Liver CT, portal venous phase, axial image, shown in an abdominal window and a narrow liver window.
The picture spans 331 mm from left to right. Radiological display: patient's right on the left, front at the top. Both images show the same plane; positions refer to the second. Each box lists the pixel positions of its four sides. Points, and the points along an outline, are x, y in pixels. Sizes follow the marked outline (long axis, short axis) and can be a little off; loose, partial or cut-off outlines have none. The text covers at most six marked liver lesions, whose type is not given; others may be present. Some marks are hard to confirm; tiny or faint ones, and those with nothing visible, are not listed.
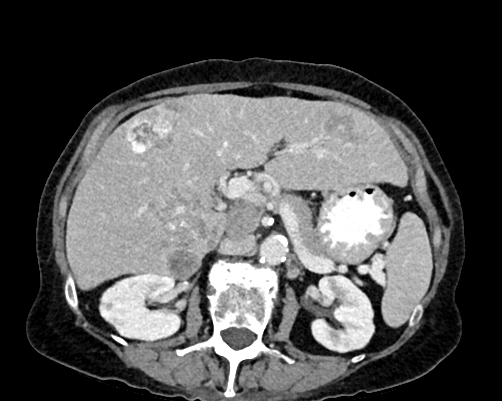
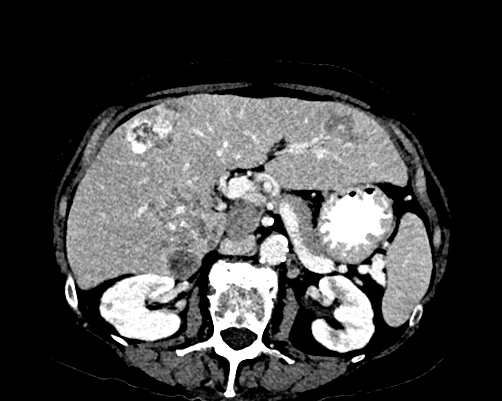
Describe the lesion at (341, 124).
Ovoid hypoattenuating focal lesion in the left liver lobe. This slice passes near its lower end. Its attenuation is about 100 HU; the adjacent liver is about 130 HU.
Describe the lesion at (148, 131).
Lesion with heterogeneous contrast enhancement in the liver. This slice passes near its upper end. Its values run from about 80 to 230 HU.
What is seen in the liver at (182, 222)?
Heterogeneously enhancing lesion in the liver. This slice passes near its upper end. Its values run from about 60 to 160 HU. It could be a cluster of lesions or two adjacent lesions that have merged.